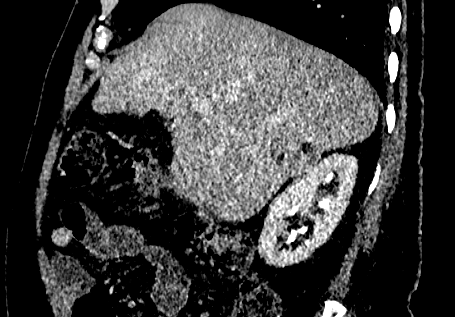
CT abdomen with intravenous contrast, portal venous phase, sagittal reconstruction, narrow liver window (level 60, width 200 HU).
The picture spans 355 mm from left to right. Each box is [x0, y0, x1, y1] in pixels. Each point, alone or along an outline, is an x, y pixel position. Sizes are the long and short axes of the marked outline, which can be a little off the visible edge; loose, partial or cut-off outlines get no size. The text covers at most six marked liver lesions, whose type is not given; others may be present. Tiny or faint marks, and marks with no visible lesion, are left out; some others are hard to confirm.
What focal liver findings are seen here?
Ovoid hypoattenuating lesion in the right hepatic lobe, about 3.6 x 2.6 cm.
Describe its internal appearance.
Its attenuation is about 60 HU; the adjacent liver is about 80 HU. It is partially enhancing, ranging from about -15 to 105 HU.
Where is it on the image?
Position: [271, 134, 315, 172].